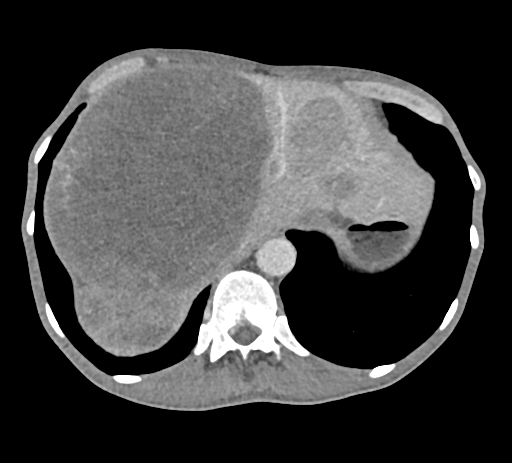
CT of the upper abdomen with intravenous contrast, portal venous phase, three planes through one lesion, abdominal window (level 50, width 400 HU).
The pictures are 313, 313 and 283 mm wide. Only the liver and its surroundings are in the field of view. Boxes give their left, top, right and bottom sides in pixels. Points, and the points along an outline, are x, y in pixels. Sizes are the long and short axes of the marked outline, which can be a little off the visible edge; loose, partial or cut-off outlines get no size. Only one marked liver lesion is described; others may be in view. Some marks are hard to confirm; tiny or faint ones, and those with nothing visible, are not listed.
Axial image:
A hypoattenuating lesion is seen in the left liver lobe; it measures about 6.4 x 4.0 cm overall on this slice. Its attenuation is about 85 HU; the adjacent liver is about 110 HU. Its outline is notched, as when neighboring lesions touch. Location on the image: left=287, top=97, right=355, bottom=199.
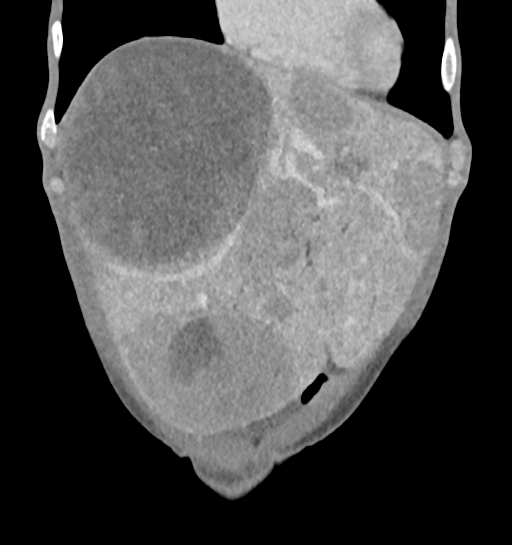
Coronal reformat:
4.7 x 3.6 cm. Location on the image: left=287, top=69, right=352, bottom=138.
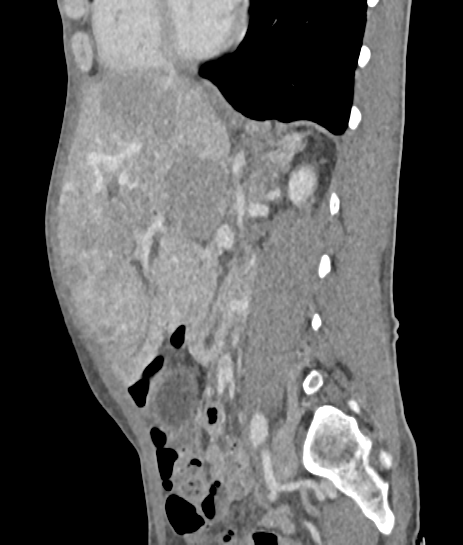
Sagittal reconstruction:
5.7 x 3.9 cm. Its bounding box is left=99, top=69, right=178, bottom=140.
Summary: The lesion has a longest axial diameter of 64 mm over all slices, spans 44 mm from top to bottom and holds about 48 mL.